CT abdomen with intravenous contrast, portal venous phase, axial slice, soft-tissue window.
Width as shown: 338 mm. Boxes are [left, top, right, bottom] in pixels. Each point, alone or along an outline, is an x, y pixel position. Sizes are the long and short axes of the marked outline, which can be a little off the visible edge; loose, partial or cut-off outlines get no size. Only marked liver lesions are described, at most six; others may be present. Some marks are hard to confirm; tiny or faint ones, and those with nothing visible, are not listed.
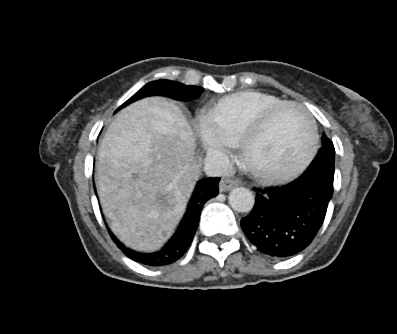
Findings: Rounded hypoattenuating, poorly enhancing lesion in the right lobe. This slice passes near its upper end. It is hypoattenuating to the liver parenchyma by about 40 HU (55 versus 95 HU). Location on the image: (163, 201).
IMPRESSION: Rounded hypoattenuating, poorly enhancing lesion in the right lobe.